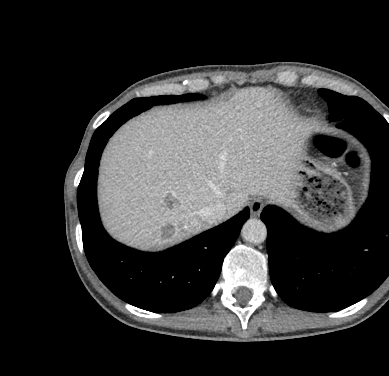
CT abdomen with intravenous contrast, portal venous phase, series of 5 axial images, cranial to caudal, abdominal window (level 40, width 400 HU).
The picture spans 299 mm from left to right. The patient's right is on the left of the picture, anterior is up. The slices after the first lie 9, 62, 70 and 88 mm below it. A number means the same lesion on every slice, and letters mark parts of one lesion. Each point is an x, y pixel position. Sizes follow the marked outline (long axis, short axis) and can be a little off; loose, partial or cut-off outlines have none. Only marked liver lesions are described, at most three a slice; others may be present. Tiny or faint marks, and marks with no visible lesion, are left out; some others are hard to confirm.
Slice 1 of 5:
Two focal liver lesions are marked on this slice. (1) 12 by 11 mm rounded hypoattenuating, poorly enhancing lesion in the right liver lobe, at (170, 202). (2) Rounded hypoattenuating, poorly enhancing lesion, 12 by 10 mm, in the right liver lobe, at (167, 231). Lesion 1's attenuation is about 55 HU; the adjacent liver is about 110 HU.
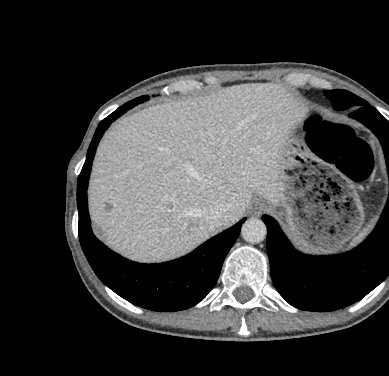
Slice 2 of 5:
At least two marked liver lesions are seen on this slice. (3) Hypoattenuating focal lesion, 7 mm, in the right hepatic lobe, at (108, 207). (4) Hypoattenuating lesion in the liver, at (192, 224). It is larger on the slices above. Lesion 3 is too small to characterize.
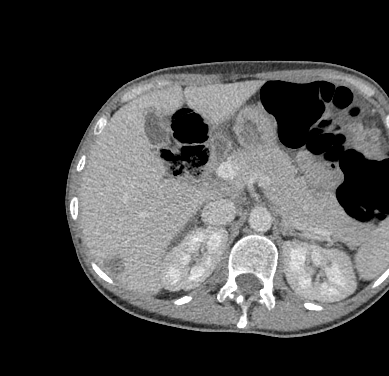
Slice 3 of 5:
(5) A hypoattenuating, poorly enhancing focal lesion is seen in the right liver lobe, toward the back; it measures about 17 by 15 mm on this slice. It measures about 45 HU against about 100 HU in the liver around it.
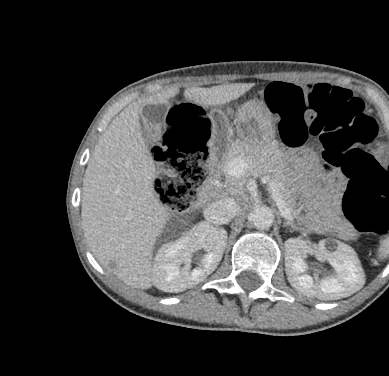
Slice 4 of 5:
(5) This slice shows a hypoattenuating lesion in the right liver lobe, posteriorly. It is larger on the slices above. Location on the image: (112, 264).
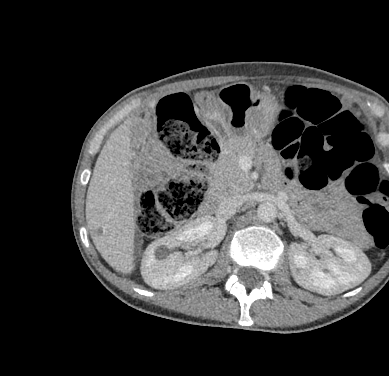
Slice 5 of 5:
(6) Hypoattenuating lesion in the right lobe, about 7 mm. At this size it is too small to characterize. Location on the image: (98, 231).
Impression: These slices show six marked liver lesions. The largest is 1.7 x 1.5 x 1.7 cm in extent (transverse x anteroposterior x craniocaudal), about 2.4 mL.